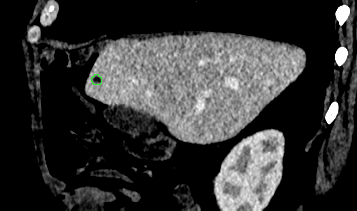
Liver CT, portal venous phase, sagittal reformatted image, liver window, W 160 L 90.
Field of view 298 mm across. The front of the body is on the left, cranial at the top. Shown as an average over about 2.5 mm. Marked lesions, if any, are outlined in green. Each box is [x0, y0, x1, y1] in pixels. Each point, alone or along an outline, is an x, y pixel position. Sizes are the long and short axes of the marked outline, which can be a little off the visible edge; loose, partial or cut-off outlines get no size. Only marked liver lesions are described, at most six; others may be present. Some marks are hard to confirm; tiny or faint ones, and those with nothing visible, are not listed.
There is a hypoattenuating focal lesion in the liver, measuring about 0.8 cm. At this size it is too small to characterize.